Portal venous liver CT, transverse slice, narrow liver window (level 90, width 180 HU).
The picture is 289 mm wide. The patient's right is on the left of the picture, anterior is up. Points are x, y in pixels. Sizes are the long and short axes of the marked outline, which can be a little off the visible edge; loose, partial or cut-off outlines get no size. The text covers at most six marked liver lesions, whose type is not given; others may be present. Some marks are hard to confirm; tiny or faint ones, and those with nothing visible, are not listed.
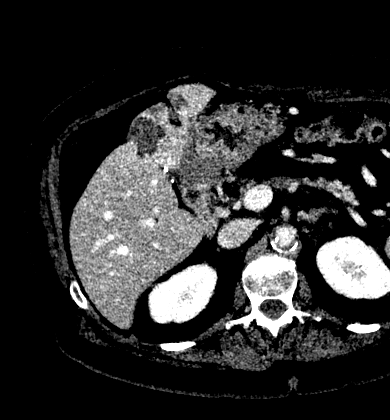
This slice shows two marked liver lesions. (1) 3.0 x 2.7 cm rounded hypoattenuating, poorly enhancing mass lesion mainly in the right lobe, subcapsular, at (147, 134). (2) 1.2 x 0.9 cm hypoattenuating lesion in the liver, at (176, 98). Lesion 1's attenuation is about 50 HU; the adjacent liver is about 120 HU. It is well circumscribed.